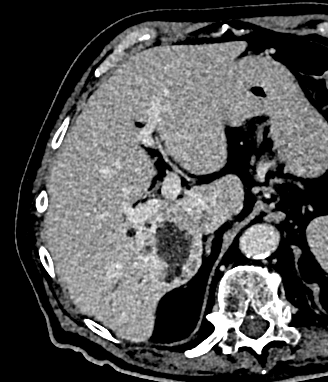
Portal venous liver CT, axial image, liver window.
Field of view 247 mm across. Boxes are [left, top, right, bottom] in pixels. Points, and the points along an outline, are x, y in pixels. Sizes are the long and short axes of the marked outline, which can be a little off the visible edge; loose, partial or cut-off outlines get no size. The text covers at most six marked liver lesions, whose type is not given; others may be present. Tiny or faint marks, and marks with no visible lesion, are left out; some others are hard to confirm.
Findings: There is a large lobulated hypoattenuating lesion mostly in the right hepatic lobe. Its attenuation is about 40 HU; the adjacent liver is about 110 HU. It enhances only in part, measuring from about 10 to 110 HU. It may consist of adjoining lesions. It lies at (173, 242).
IMPRESSION: Large lobulated hypoattenuating lesion mostly in the right hepatic lobe on this slice.